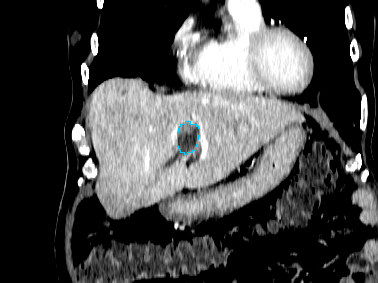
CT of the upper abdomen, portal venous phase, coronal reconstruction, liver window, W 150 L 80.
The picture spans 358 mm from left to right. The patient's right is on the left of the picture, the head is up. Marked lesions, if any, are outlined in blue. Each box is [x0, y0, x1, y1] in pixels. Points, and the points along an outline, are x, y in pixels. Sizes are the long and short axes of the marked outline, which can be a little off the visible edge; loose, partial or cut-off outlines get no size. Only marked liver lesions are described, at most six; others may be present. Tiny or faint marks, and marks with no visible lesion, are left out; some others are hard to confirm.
Description: Oval poorly enhancing, hypoattenuating mass in the liver, about 30 x 19 mm. Its attenuation is about 50 HU; the adjacent liver is about 120 HU.
Impression: Oval poorly enhancing, hypoattenuating mass in the liver, 3.0 cm on this plane.